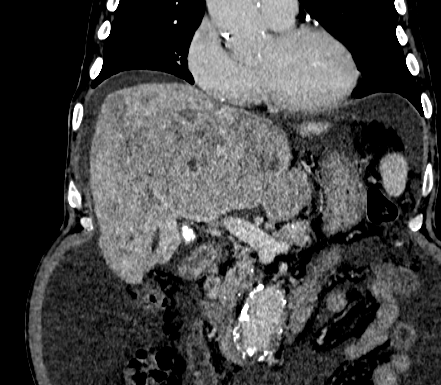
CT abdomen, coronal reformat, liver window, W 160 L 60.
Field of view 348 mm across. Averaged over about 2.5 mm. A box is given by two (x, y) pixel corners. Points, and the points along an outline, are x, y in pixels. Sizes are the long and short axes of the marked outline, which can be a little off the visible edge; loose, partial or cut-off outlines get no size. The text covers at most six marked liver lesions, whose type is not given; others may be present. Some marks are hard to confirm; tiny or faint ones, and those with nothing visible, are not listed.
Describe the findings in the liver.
At least two marked liver lesions are seen on this plane. (1) Large lobulated heterogeneous lesion, mostly in the left hepatic lobe, at (228, 151). (2) Round faintly hypoattenuating focal lesion, 21 x 19 mm, in the right lobe, outline (119, 96) (122, 96) (124, 99) (127, 106) (127, 111) (125, 117) (120, 121) (117, 121) (116, 119) (106, 116) (104, 113) (104, 106) (109, 101) (118, 98).
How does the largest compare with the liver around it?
Lesion 1 could be a cluster of lesions or two adjacent lesions that have merged.